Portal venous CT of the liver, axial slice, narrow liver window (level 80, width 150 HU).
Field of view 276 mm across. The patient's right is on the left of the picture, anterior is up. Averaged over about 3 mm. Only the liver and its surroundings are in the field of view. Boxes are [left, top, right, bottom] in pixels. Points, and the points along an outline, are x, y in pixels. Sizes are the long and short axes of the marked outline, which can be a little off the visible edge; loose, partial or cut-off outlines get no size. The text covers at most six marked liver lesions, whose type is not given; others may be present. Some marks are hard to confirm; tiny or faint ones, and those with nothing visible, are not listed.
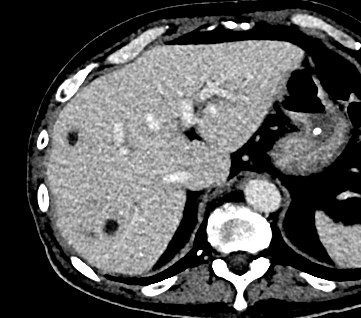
This slice shows two marked liver lesions. (1) 1.2 x 1.1 cm rounded hypoattenuating lesion in the right lobe, toward the back, outline 107,220 114,220 118,224 117,229 111,234 108,234 104,231 104,225. (2) Oval hypoattenuating focal lesion, 1.2 x 0.9 cm, in the right lobe, outline 70,131 77,132 77,140 73,145 69,144 67,140 67,134. Lesion 1 measures about 15 HU against about 100 HU in the liver around it. Its margin is well defined.